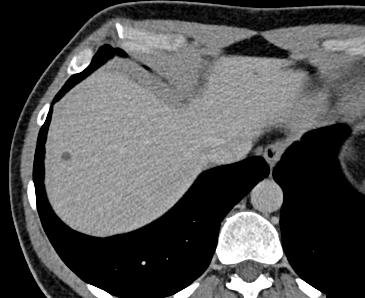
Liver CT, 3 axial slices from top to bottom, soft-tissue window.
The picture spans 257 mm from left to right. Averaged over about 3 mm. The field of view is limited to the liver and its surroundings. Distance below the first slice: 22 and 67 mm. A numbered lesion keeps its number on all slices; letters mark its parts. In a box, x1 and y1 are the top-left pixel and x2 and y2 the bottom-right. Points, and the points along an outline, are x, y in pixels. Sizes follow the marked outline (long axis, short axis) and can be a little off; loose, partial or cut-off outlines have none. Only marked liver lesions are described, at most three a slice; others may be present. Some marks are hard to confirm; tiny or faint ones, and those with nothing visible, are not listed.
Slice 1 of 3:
(1) This slice shows a hypoattenuating lesion in the right liver lobe, about 7 mm. At this size it is too small to characterize. Location on the image: x1=61 y1=152 x2=70 y2=160.
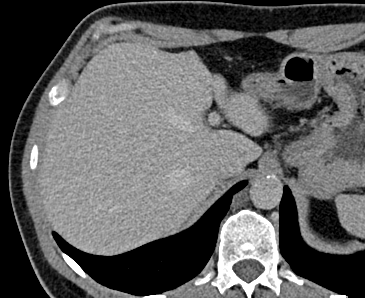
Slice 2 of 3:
No marked lesion here.
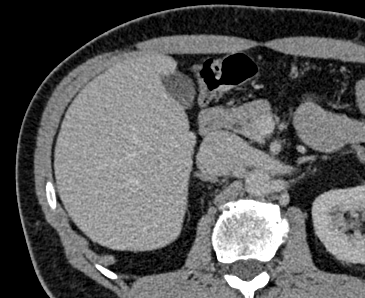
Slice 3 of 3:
No liver lesion is outlined on this slice.
Summary: One liver lesion is marked in the scan in the right lobe.